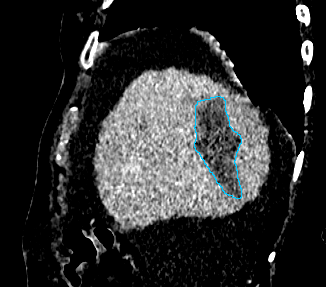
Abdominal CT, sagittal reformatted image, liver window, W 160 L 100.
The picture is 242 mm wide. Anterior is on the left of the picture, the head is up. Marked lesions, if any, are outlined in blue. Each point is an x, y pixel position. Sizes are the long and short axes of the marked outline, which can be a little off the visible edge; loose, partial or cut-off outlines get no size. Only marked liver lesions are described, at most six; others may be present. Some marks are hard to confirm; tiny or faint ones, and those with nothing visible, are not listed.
{"findings": "This plane shows a lobulated hypoattenuating lesion in the right hepatic lobe, about 77 x 32 mm overall.", "appearance": "It is hypoattenuating to the liver parenchyma by about 55 HU (65 versus 120 HU). It could be a cluster of lesions or two adjacent lesions that have merged.", "impression": "Lobulated hypoattenuating lesion in the right hepatic lobe, up to 7.7 cm here."}